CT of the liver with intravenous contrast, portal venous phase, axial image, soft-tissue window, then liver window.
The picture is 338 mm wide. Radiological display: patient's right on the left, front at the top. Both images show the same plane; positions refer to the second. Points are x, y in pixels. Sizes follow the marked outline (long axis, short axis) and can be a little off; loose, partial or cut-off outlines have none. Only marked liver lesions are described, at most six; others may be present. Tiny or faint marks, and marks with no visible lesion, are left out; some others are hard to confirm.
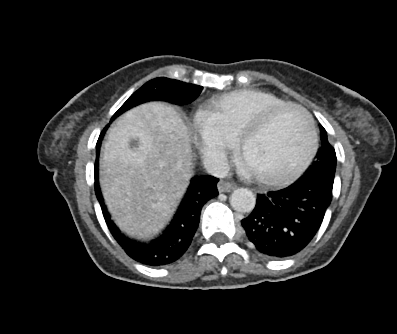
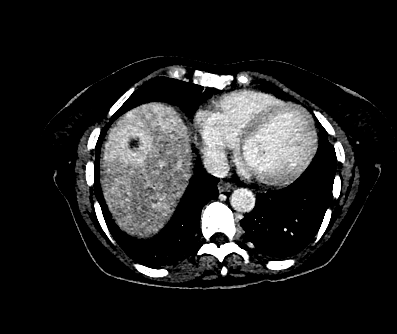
There is a lesion with heterogeneous enhancement in the right hepatic lobe. It is partially enhancing, ranging from about 30 to 140 HU. Location on the image: (132, 145).